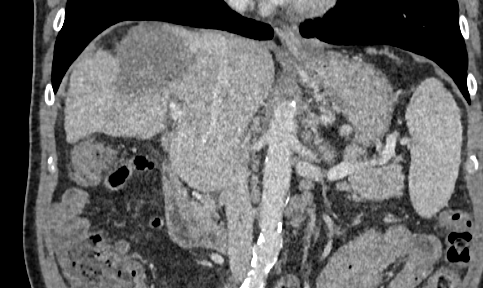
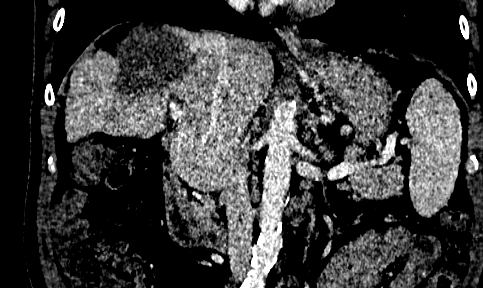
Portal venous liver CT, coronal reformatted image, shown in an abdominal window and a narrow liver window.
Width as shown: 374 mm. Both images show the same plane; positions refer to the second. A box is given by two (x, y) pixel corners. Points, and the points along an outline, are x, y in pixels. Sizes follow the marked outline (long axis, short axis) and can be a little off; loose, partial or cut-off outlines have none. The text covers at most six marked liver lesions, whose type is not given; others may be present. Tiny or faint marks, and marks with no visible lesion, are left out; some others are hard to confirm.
This plane shows a poorly enhancing, hypoattenuating mass lesion in the right hepatic lobe, subcapsular, about 65 x 51 mm. It is hypoattenuating to the liver parenchyma by about 50 HU (40 versus 90 HU). It lies within (117, 23)-(194, 95).